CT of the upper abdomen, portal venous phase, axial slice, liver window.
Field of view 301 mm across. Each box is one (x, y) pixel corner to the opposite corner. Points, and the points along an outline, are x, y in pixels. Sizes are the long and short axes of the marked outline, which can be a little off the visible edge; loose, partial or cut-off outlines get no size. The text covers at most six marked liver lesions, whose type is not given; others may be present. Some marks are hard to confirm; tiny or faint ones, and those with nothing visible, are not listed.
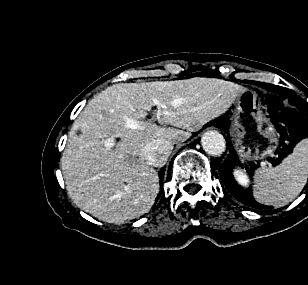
Description: This slice shows two marked liver lesions. (1) Hypoattenuating focal lesion in the right lobe, at (132, 159). (2) 7 mm hypoattenuating lesion in the right liver lobe, within (75, 129) to (81, 135). Lesion 2 is too small to characterize. Lesion 1's attenuation is about 90 HU; the adjacent liver is about 110 HU.
Impression: Multiple liver lesions in the right lobe.